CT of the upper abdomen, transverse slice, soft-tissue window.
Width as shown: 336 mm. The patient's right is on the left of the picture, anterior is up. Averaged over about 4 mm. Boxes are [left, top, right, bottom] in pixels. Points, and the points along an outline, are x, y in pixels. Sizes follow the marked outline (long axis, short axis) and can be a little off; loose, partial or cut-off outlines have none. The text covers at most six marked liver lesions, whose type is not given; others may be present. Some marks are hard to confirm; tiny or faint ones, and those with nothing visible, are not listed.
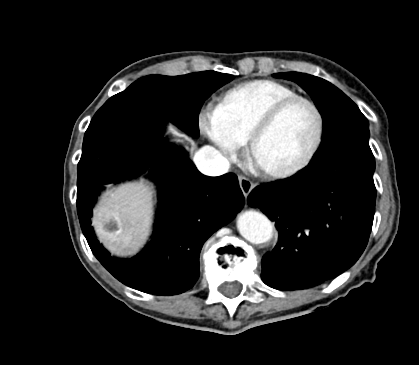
FINDINGS: Hypoattenuating lesion in the right lobe. This slice passes near its upper end. It measures about 45 HU against about 125 HU in the liver around it. Its margin is well defined. Location on the image: (109, 225).
Conclusion: Hypoattenuating lesion in the right lobe.